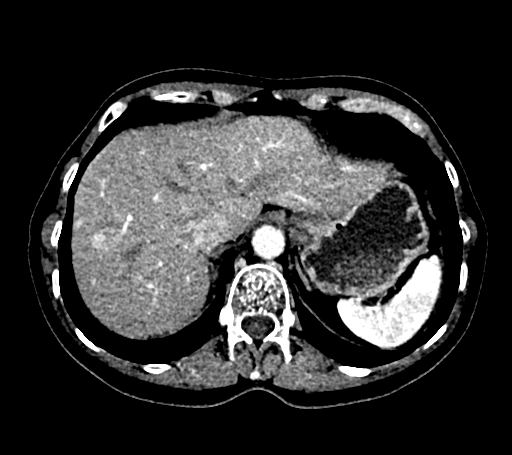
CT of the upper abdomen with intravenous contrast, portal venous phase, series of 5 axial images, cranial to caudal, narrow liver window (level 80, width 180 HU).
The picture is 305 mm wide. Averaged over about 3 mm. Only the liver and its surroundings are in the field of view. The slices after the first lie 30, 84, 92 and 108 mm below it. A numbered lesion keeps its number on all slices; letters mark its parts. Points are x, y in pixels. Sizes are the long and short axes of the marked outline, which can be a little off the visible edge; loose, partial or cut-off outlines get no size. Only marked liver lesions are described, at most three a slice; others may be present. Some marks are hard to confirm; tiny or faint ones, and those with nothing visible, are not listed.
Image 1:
(1) A hyperattenuating lesion is seen in the right hepatic lobe; it measures about 1.2 x 1.0 cm on this slice. It measures about 130 HU against about 90 HU in the liver around it. It lies at (100, 241).
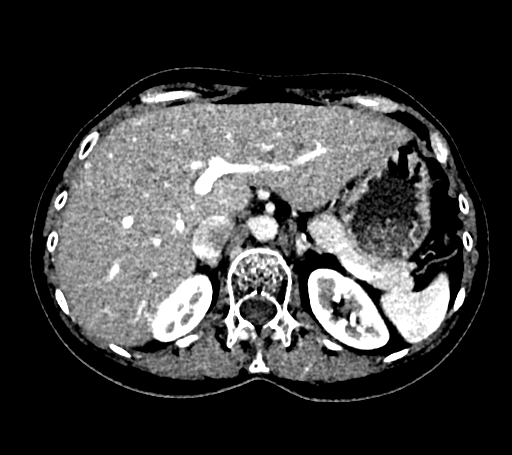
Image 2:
No focal liver lesion is marked on this slice.
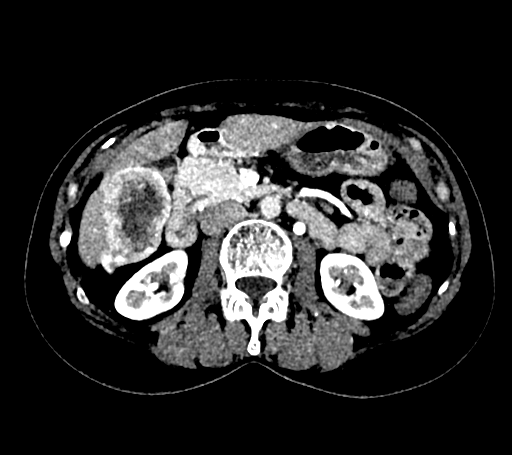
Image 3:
(2) Mass lesion with heterogeneous contrast enhancement in the right lobe. It is partially enhancing, ranging from about 30 to 145 HU. Location on the image: (133, 201).
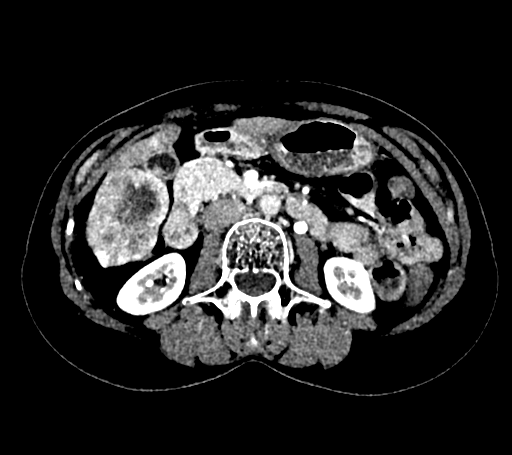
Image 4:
(2) Mass with heterogeneous contrast enhancement in the right lobe. It is partially enhancing, ranging from about 35 to 135 HU. Position: (129, 210).
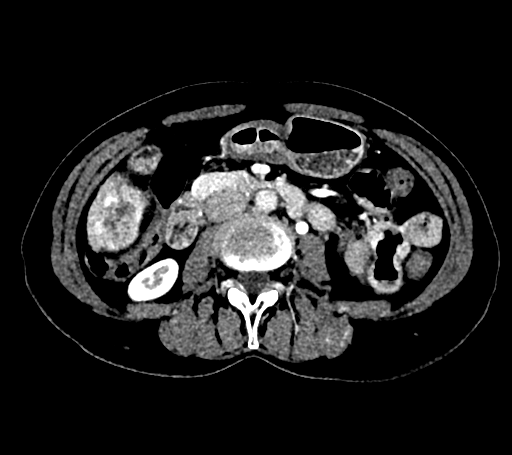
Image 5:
(2) This slice shows a hypoattenuating lesion in the right lobe. This slice passes near its lower end. It measures about 90 HU against about 115 HU in the liver around it. It enhances unevenly, from about 55 to 120 HU. It lies at (121, 215).
Conclusion: These slices show two marked liver lesions in the right lobe.